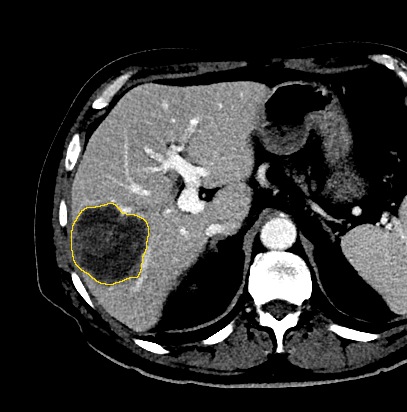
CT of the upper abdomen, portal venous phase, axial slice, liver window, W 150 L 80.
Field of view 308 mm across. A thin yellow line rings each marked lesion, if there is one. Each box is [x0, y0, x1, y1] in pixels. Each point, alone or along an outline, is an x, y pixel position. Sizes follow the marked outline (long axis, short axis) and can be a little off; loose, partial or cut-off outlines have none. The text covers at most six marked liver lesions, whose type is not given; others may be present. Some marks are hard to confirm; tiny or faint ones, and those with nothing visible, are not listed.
{"findings": "This slice shows a round hypoattenuating lesion in the right hepatic lobe, about 64 x 60 mm.", "appearance": "Its attenuation is about 30 HU; the adjacent liver is about 90 HU.", "impression": "Round hypoattenuating lesion in the right hepatic lobe, up to 6.4 cm here."}